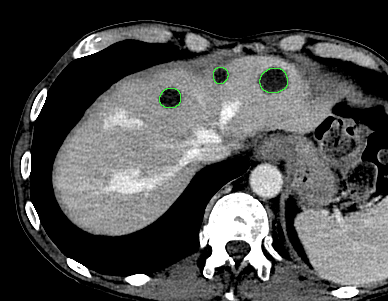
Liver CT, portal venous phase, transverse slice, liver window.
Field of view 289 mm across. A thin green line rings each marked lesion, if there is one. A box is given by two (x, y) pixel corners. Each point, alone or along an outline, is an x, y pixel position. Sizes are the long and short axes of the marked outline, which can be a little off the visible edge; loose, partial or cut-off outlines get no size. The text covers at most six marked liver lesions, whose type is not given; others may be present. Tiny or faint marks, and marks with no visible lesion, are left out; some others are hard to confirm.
Findings: Three focal liver lesions are marked on this slice. (1) 2.0 x 1.7 cm rounded hypoattenuating focal lesion in the left liver lobe, at (274, 80). (2) 1.6 x 1.4 cm rounded hypoattenuating focal lesion in the liver, at (170, 98). (3) Round hypoattenuating lesion, 1.2 x 1.0 cm, in the left liver lobe, at (220, 75). Lesion 1's attenuation is about 10 HU; the adjacent liver is about 110 HU. It is well circumscribed.
Summary: Three liver lesions, the largest 2.0 cm on this slice. All are hypoattenuating to the liver.